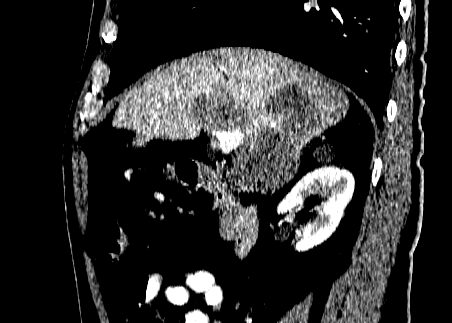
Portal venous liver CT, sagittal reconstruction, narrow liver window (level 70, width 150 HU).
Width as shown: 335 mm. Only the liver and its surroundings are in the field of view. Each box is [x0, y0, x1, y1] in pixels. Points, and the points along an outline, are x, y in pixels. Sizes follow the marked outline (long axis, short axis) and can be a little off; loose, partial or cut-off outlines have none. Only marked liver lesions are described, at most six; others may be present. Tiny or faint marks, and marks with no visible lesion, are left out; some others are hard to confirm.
FINDINGS: One marked liver lesion appears as two separate parts on this plane. (1a) Lobulated poorly enhancing, hypoattenuating part, 89 by 41 mm overall, in the right lobe, abutting the liver capsule, outline 285,83 296,83 306,91 319,115 319,122 307,134 291,135 297,165 293,175 287,181 274,189 240,189 233,185 230,174 239,156 254,147 256,137 262,129 265,127 282,128 280,119 269,114 267,101. (1b) Hypoattenuating part, in the liver, at (217, 109). Part 1a is hypoattenuating to the liver parenchyma by about 35 HU (50 versus 85 HU). It may consist of adjoining lesions.